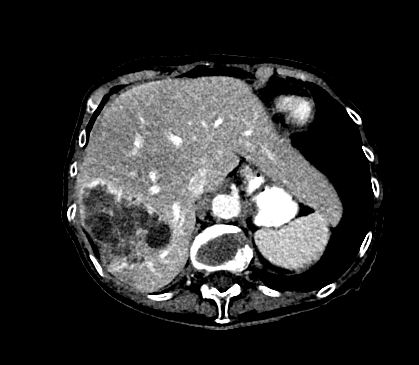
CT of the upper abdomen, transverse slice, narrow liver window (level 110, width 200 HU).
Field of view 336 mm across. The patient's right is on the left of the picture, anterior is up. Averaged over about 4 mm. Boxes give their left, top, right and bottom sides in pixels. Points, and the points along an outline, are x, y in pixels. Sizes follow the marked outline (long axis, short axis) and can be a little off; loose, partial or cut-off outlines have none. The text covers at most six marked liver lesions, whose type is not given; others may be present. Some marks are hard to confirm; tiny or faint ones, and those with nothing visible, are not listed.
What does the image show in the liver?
This slice shows a hypoattenuating lesion in the right liver lobe, about 80 by 56 mm.
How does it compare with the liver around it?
Its attenuation is about 65 HU; the adjacent liver is about 130 HU. It is heterogeneous, ranging from about 30 to 120 HU.
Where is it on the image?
Its bounding box is left=82, top=185, right=171, bottom=267.